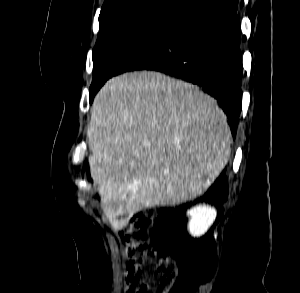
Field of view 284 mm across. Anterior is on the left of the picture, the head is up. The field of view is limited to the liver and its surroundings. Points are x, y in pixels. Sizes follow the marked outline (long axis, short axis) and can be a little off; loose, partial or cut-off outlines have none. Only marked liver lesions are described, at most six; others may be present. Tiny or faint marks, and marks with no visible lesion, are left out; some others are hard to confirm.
CT of the upper abdomen, portal venous phase, sagittal reformat, liver window, W 160 L 90.
On this image: This plane shows a hypoattenuating lesion in the right hepatic lobe, posteriorly, about 8 mm. It is too small to characterize. Position: (204, 178).
Summary: Hypoattenuating lesion in the right hepatic lobe, 8 mm on this plane.